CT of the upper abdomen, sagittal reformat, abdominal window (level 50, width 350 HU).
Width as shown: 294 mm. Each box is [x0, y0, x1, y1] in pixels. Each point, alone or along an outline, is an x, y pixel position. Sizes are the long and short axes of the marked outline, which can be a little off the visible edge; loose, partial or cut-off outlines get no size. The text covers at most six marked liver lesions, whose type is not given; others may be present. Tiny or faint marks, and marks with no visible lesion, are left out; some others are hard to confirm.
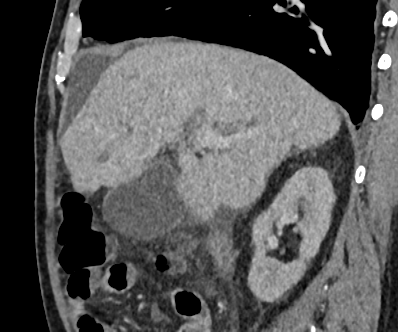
Description: Hypoattenuating focal lesion in the left liver lobe, about 1.0 x 0.8 cm. It measures about 40 HU against about 85 HU in the liver around it. Location on the image: [97, 150, 109, 162].
Impression: Hypoattenuating focal lesion in the left liver lobe, up to 1.0 cm here.